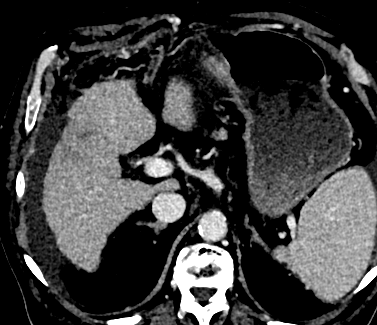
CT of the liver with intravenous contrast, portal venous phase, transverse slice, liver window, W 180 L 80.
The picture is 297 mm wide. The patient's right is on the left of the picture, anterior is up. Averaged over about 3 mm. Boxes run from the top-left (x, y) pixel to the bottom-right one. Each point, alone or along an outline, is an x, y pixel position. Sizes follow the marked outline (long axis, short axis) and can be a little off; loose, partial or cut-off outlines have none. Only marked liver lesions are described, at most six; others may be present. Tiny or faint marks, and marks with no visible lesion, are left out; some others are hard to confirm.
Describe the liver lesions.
There is a hypoattenuating lesion in the right lobe. This slice passes near its lower end.
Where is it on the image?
Position: (84, 134).